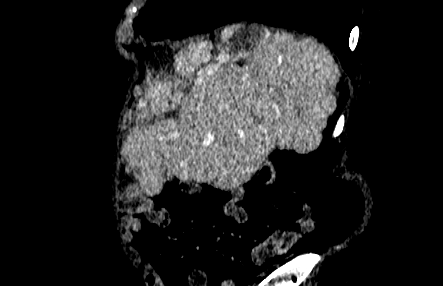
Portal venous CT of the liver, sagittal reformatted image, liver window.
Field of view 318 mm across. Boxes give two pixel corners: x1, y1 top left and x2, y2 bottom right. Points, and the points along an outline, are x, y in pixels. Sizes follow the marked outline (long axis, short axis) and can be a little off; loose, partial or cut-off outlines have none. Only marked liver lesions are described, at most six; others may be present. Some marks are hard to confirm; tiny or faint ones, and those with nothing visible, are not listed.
{"findings": "Two marked liver lesions are seen on this plane. (1) Hypoattenuating focal lesion, 28 x 16 mm, in the right hepatic lobe, within x1=227 y1=24 x2=260 y2=56. (2) Hypoattenuating focal lesion, in the right hepatic lobe, posteriorly, abutting the liver capsule, at (297, 35).", "appearance": "Lesion 1's attenuation is about 65 HU; the adjacent liver is about 110 HU.", "impression": "Two liver lesions in the right lobe, the largest 2.8 cm on this plane."}